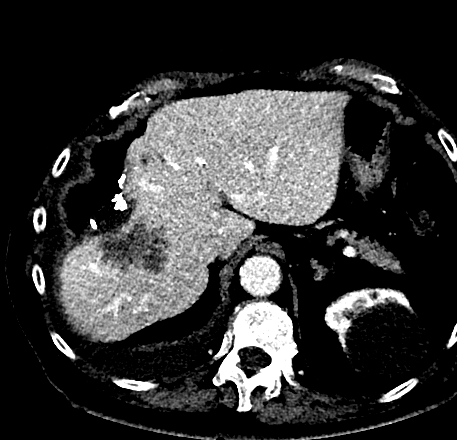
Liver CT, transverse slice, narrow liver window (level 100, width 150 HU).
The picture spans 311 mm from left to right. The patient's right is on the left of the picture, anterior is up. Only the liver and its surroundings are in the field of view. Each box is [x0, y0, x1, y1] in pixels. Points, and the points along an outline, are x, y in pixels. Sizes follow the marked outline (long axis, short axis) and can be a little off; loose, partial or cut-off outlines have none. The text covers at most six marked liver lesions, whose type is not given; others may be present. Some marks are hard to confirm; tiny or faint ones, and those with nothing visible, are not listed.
Two marked liver lesions are seen on this slice. (1) Hypoattenuating mass lesion, in the right lobe, at (124, 246). (2) Hypoattenuating lesion, 5 mm, in the liver, within [142, 157, 147, 163]. At this size, lesion 2 is too small to characterize. Lesion 1 is hypoattenuating to the liver parenchyma by about 55 HU (70 versus 125 HU). It is heterogeneous, ranging from about 40 to 105 HU.